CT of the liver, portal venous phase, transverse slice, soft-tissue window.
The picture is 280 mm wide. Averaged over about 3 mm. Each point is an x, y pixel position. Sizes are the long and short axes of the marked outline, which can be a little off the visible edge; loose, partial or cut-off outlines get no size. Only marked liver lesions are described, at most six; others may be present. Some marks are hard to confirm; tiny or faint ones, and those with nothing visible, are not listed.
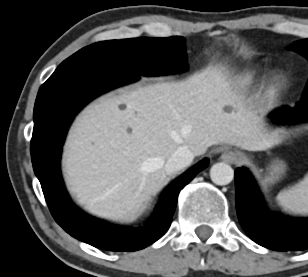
Findings: This slice shows four marked liver lesions. (1) Hypoattenuating lesion, 10 by 8 mm, in the left hepatic lobe, at (228, 109). (2) Hypoattenuating lesion, 7 mm, in the liver, at (122, 106). (3) 7 mm hypoattenuating lesion in the right liver lobe, at (129, 130). (4) 4 mm hypoattenuating lesion in the right lobe, at (93, 143). Lesions 2, 3 and 4 are too small to characterize. Lesion 1 measures about 25 HU against about 115 HU in the liver around it. It is well circumscribed.
Conclusion: Multiple liver lesions in both lobes, up to 1.0 cm here. All are hypoattenuating to the liver.